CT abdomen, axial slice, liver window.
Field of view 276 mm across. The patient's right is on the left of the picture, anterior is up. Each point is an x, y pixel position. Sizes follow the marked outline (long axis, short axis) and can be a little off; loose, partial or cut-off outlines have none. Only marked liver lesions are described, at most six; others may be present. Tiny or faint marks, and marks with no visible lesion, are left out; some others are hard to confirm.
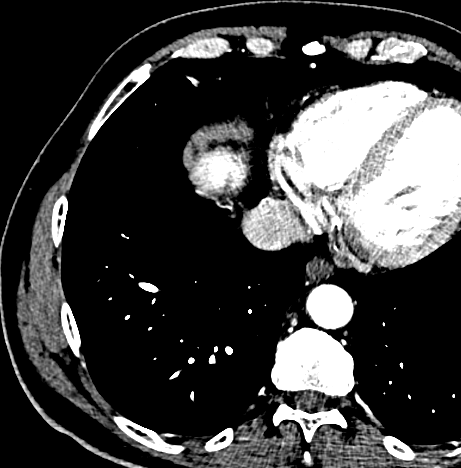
Lesion in the liver, subcapsular. It is larger on the slices below. Its attenuation is heterogeneous. Position: (215, 172).